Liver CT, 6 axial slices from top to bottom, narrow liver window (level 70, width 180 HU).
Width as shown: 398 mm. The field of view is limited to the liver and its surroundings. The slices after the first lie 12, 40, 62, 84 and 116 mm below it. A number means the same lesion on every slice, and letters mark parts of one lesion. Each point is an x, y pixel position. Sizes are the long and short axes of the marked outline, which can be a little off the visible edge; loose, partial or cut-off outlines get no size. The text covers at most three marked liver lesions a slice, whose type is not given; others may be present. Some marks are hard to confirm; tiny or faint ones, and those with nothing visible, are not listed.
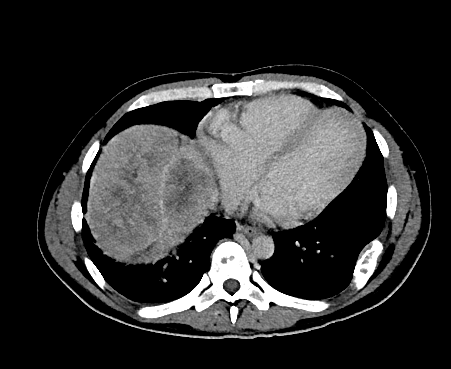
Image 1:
(1) This slice shows a large nearly isoattenuating mass lesion mostly in the right hepatic lobe, abutting the liver capsule. Its attenuation is about 65 HU; the adjacent liver is about 70 HU. It lies at (141, 178).
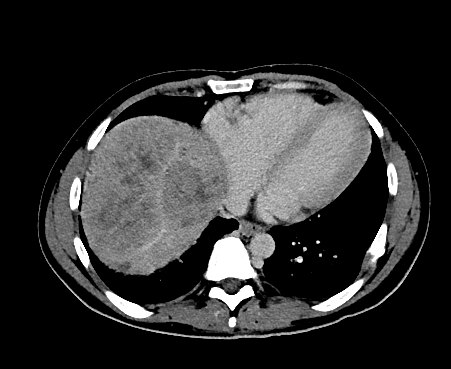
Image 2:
(1) This slice shows a mildly hypoattenuating mass in the liver, about 13.7 x 11.1 cm. Its attenuation is about 65 HU; the adjacent liver is about 80 HU.
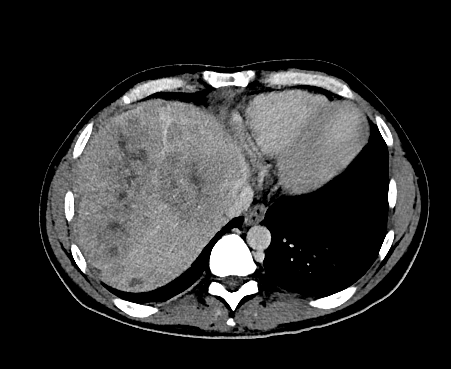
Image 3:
This slice shows two marked liver lesions. (1) Large lobulated heterogeneous lesion in the liver, at (121, 172). (2) Rounded hypoattenuating lesion, 1.2 x 1.0 cm, in the right liver lobe, posteriorly, at (136, 283). Lesion 1's outline is notched, as when neighboring lesions touch.
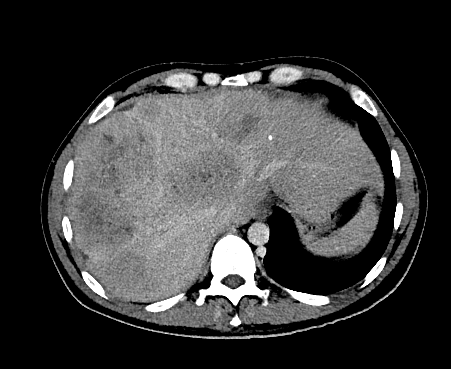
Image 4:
There are at least three marked areas on this slice; they are parts of at least two liver lesions. (1a) Heterogeneous part, 14.1 x 7.2 cm, mainly in the right lobe, at (115, 185). (1b) 6.7 x 4.8 cm mildly hypoattenuating part in the liver, at (207, 180). (3) Mildly hypoattenuating lesion in the left lobe, at (239, 120).
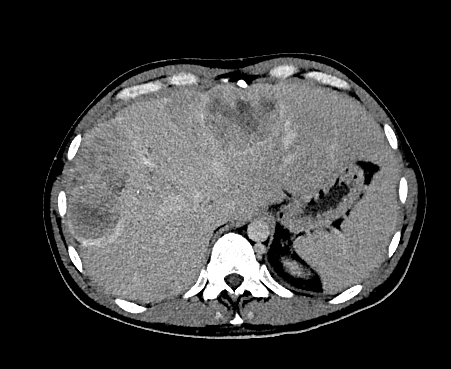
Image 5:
At least two marked liver lesions are seen on this slice. (1) 9.7 x 5.6 cm ovoid slightly hypoattenuating mass in the right liver lobe, at (104, 193). (3) Rounded slightly hypoattenuating lesion, 6.6 x 5.6 cm, in the left hepatic lobe, at (236, 118). Lesion 1 is hypoattenuating to the liver parenchyma by about 10 HU (70 versus 80 HU).
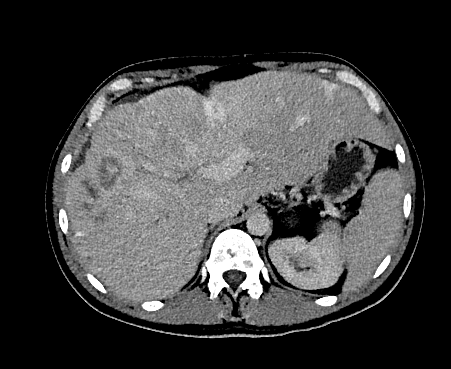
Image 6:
(1) Large heterogeneous mass lesion in the right liver lobe. This slice passes near its lower end. It lies at (102, 178).
Impression: These slices show three marked liver lesions in both lobes.